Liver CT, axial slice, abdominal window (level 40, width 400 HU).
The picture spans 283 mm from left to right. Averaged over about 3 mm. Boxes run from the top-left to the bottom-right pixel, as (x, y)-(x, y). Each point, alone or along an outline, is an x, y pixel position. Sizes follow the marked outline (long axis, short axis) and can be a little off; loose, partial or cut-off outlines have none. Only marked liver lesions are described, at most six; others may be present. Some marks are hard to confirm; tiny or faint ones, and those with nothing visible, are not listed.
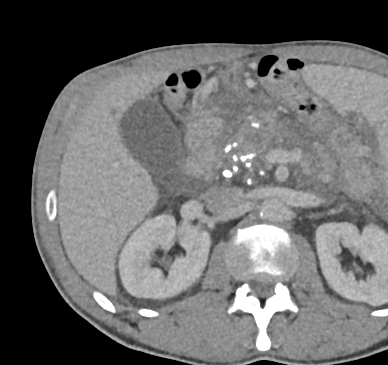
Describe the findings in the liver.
There is a hypoattenuating focal lesion in the right hepatic lobe, toward the front, measuring about 0.6 cm. It is too small to characterize.
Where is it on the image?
Its bounding box is (110, 108)-(117, 115).